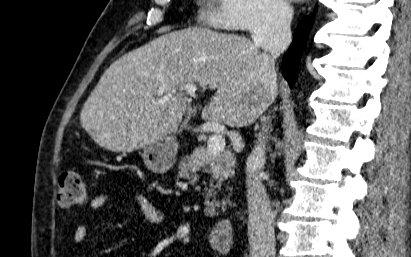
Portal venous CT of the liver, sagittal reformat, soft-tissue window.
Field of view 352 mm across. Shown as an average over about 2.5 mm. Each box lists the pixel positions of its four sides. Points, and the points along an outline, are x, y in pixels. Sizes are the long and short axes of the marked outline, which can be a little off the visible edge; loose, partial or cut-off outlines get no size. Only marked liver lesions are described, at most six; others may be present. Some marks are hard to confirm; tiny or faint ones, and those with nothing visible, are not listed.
- Findings: Rounded hypoattenuating lesion in the liver, about 23 x 22 mm.
- Appearance: It measures about 60 HU against about 90 HU in the liver around it.
- Position: It lies within left=242, top=83, right=268, bottom=108.
- Impression: Rounded hypoattenuating lesion, 2.3 cm, in the liver.